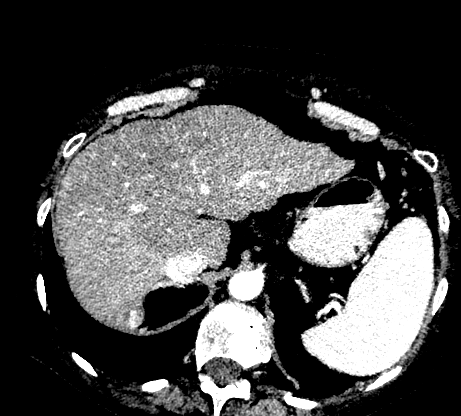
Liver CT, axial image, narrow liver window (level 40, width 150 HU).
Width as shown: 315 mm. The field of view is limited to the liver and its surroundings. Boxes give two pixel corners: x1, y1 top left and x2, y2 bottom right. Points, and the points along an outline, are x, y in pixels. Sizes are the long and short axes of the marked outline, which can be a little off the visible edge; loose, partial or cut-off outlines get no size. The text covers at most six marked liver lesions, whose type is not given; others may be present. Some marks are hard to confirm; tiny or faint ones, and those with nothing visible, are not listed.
Findings: A hyperattenuating lesion is seen in the right liver lobe, toward the back. This slice passes near its upper end. Location on the image: (133, 318).
Conclusion: Hyperattenuating lesion in the right liver lobe on this slice.